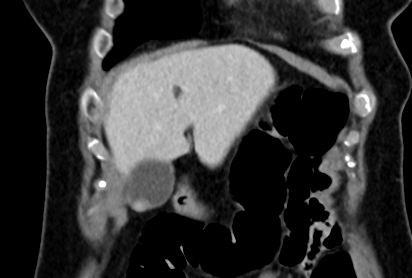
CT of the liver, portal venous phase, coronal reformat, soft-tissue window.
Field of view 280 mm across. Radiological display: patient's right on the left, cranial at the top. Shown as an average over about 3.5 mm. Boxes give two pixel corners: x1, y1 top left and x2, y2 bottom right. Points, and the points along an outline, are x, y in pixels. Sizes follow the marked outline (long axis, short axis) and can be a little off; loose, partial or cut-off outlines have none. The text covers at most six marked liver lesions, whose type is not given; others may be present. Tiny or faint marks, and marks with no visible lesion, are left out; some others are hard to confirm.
An ovoid hypoattenuating focal lesion is seen in the left lobe; it measures about 1.0 x 0.7 cm on this plane. It is hypoattenuating to the liver parenchyma by about 120 HU (15 versus 135 HU). Its margin is well defined. Location on the image: x1=173 y1=85 x2=182 y2=99.